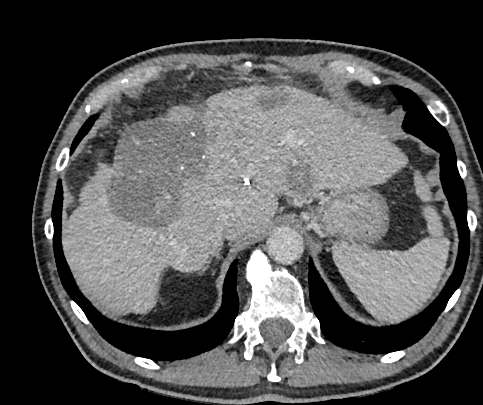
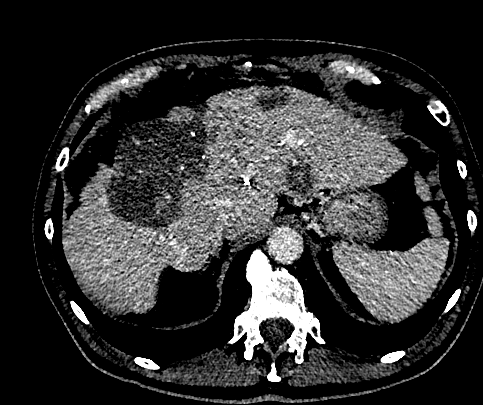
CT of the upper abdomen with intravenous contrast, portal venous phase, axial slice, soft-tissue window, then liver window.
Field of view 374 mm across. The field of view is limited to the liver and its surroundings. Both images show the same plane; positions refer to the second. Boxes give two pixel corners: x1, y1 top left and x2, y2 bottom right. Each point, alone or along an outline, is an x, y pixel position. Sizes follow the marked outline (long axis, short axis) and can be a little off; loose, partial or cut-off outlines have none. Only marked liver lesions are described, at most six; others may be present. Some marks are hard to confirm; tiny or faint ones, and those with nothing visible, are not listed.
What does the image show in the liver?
This slice shows at least three marked liver lesions. (1) Poorly enhancing, hypoattenuating lesion, 99 x 63 mm, mostly in the right hepatic lobe, within x1=107 y1=116 x2=203 y2=228. (2) 27 x 24 mm poorly enhancing, hypoattenuating focal lesion in the left liver lobe, within x1=285 y1=162 x2=315 y2=194. (3) Poorly enhancing, hypoattenuating lesion in the left liver lobe, abutting the liver capsule, at (272, 96).
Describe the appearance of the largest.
Lesion 1 is hypoattenuating to the liver parenchyma by about 50 HU (40 versus 90 HU).